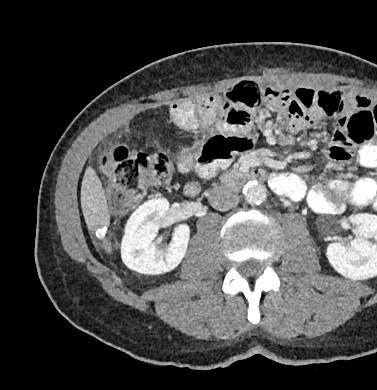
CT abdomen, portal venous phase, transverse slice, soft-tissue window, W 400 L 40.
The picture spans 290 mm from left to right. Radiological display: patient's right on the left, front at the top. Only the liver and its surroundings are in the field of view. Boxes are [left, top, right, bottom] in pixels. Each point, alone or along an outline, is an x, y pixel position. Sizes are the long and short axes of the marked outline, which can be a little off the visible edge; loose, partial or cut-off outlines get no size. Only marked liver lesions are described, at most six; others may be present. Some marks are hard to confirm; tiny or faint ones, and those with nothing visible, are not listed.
Findings: Lesion in the right liver lobe, about 12 by 10 mm. A markedly hyperattenuating focus of over 300 HU lies within it at (103, 230). Its edge follows 99,227 104,228 106,232 106,239 103,242 98,241 94,234 95,230.
Impression: Lesion in the right liver lobe, up to 1.2 cm here.